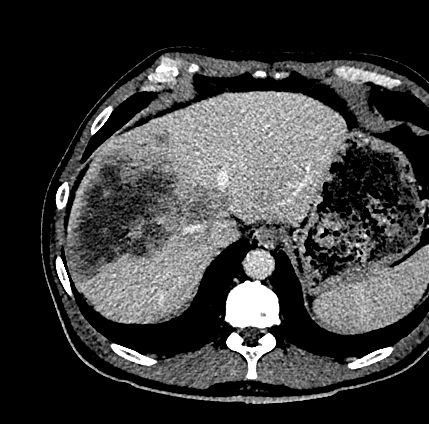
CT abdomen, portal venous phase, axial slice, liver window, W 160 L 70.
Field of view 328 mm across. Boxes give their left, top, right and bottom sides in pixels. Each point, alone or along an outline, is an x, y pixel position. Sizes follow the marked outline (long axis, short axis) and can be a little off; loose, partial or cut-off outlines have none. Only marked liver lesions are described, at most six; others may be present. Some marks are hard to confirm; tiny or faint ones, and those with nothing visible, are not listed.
This slice shows two marked liver lesions. (1) Lobulated hypoattenuating mass, 132 by 84 mm overall, mainly in the right lobe, within left=68, top=151, right=228, bottom=279. (2) Hypoattenuating lesion, 10 by 9 mm, in the liver, within left=155, top=133, right=167, bottom=144. Lesion 1 measures about 35 HU against about 90 HU in the liver around it. It is partially enhancing, ranging from about 5 to 80 HU. Its outline is notched, as when neighboring lesions touch.